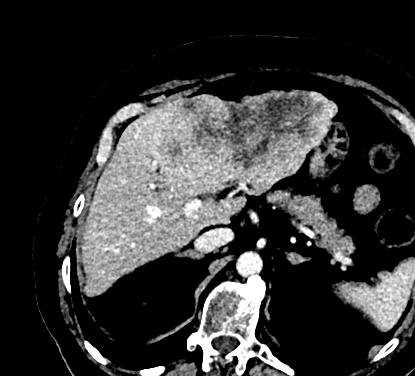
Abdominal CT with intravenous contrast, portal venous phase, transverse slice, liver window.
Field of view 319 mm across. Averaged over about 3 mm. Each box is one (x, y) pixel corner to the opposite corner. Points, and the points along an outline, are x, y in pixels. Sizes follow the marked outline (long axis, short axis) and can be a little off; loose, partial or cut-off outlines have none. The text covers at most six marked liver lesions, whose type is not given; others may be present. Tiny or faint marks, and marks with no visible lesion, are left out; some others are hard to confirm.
Findings: Large lobulated hypoattenuating lesion in the left hepatic lobe, subcapsular. It is hypoattenuating to the liver parenchyma by about 35 HU (65 versus 100 HU). It is partially enhancing, ranging from about 35 to 95 HU. It could be a cluster of lesions or two adjacent lesions that have merged. Position: (264, 131).
IMPRESSION: Large lobulated hypoattenuating lesion in the left hepatic lobe.